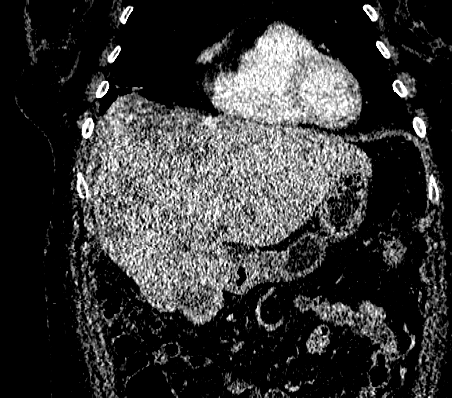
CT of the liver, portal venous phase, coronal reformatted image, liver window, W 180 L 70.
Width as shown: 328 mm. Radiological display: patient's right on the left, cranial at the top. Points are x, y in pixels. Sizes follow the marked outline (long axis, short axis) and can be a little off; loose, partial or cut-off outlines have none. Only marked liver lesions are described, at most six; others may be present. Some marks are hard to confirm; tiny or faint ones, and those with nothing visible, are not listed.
There are at least four marked areas on this plane; they are parts of at least three liver lesions. (1) Large hypoattenuating lesion, in the liver, abutting the liver capsule, at (177, 131). (2a) Large faintly hypoattenuating part in the right lobe, at (120, 197). (3) Poorly enhancing, hypoattenuating mass, 34 x 28 mm, in the liver, subcapsular, at (199, 302). (2b) Hypoattenuating part in the left liver lobe, at (246, 216). Lesion 1 measures about 60 HU against about 90 HU in the liver around it. It is partially enhancing, ranging from about 15 to 105 HU.